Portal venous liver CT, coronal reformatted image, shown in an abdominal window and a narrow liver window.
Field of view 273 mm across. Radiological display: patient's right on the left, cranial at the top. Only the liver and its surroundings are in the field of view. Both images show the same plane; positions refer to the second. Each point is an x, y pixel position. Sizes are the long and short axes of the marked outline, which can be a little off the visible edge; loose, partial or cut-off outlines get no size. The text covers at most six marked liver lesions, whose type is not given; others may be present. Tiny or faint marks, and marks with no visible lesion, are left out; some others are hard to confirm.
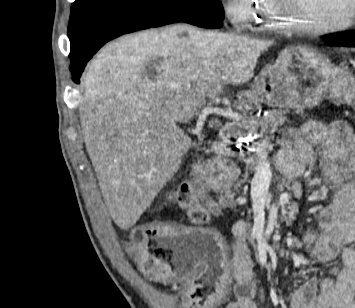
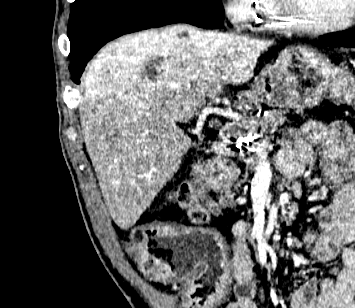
At least two marked liver lesions are seen on this plane. (1) Hypoattenuating, poorly enhancing lesion in the liver, at (150, 71). This plane passes near its edge. (2) Hypoattenuating lesion, 8 by 6 mm, in the liver, at (183, 34). Lesion 1's attenuation is about 35 HU; the adjacent liver is about 100 HU.